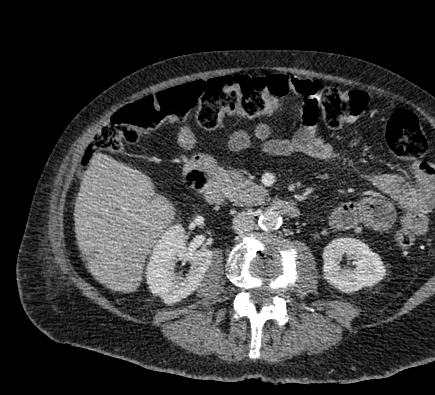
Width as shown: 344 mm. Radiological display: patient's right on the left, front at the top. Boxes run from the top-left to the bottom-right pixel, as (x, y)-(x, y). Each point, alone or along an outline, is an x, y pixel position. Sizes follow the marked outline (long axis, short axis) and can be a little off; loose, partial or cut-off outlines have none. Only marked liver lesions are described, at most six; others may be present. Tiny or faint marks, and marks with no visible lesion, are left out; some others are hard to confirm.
Portal venous CT of the liver, transverse slice, soft-tissue window.
- Findings: This slice shows a hypoattenuating lesion in the right liver lobe, toward the back, about 0.8 x 0.6 cm. At this size it is too small to characterize.
- Position: Its bounding box is (88, 251)-(97, 258).
- Impression: Hypoattenuating lesion in the right liver lobe, up to 8 mm here.